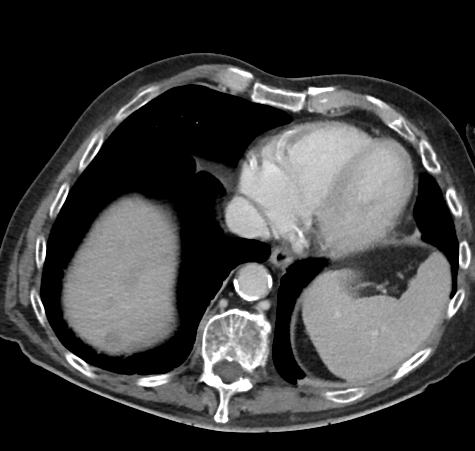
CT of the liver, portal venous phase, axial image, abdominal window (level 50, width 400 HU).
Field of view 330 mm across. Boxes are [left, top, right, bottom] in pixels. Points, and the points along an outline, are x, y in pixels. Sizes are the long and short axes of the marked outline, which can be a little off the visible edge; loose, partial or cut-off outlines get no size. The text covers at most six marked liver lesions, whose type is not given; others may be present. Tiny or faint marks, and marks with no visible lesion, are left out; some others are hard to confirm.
- Findings: At least two marked liver lesions are seen on this slice. (1) Hypoattenuating lesion, 18 by 10 mm, in the right liver lobe, within [122, 267, 138, 289]. (2) Hypoattenuating lesion in the right hepatic lobe, toward the back, at (110, 339).
- Appearance: Lesion 1 measures about 75 HU against about 95 HU in the liver around it.
- Impression: Multiple liver lesions in the right lobe, up to 1.8 cm here.